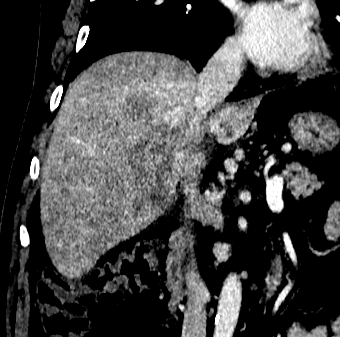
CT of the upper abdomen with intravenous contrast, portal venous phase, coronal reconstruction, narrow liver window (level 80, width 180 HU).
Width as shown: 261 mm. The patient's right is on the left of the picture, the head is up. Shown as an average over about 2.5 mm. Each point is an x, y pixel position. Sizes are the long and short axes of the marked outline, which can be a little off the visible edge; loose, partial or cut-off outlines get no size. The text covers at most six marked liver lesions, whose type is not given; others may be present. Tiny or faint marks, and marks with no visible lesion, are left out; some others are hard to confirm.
Two focal liver lesions are marked on this plane. (1) Large hypoattenuating lesion in the liver, at (154, 159). (2) 24 x 24 mm round hypoattenuating lesion in the right liver lobe, at (140, 107). Lesion 1's attenuation is about 70 HU; the adjacent liver is about 90 HU. It enhances only in part, measuring from about 30 to 100 HU. Its outline is notched, as when neighboring lesions touch.